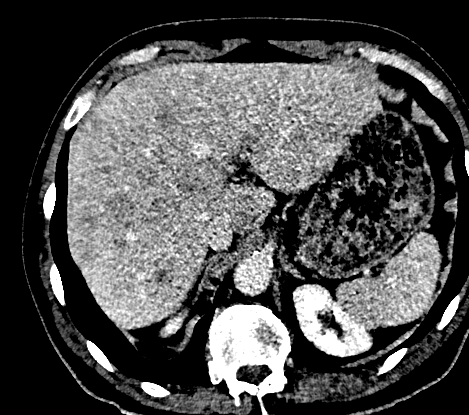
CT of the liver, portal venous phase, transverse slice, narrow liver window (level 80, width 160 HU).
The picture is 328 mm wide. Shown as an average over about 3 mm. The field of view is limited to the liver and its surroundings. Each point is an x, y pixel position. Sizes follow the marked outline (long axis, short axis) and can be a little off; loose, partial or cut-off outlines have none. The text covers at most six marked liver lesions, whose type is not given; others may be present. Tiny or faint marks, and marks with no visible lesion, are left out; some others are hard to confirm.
This slice shows at least six marked areas, which belong to at least three liver lesions. (1a) Faintly hypoattenuating part, mostly in the right hepatic lobe, at (121, 209). (1b) Hypoattenuating part in the liver, at (187, 188). (2) 16 x 15 mm rounded hypoattenuating focal lesion in the liver, at (167, 117). (1c) Faintly hypoattenuating part in the liver, at (144, 180). (3) Poorly enhancing, hypoattenuating lesion, 13 x 10 mm, in the right liver lobe, at (162, 276). (1d) Oval hypoattenuating part, 12 x 8 mm, in the right lobe, at (92, 221). Part 1a is hypoattenuating to the liver parenchyma by about 15 HU (85 versus 100 HU).